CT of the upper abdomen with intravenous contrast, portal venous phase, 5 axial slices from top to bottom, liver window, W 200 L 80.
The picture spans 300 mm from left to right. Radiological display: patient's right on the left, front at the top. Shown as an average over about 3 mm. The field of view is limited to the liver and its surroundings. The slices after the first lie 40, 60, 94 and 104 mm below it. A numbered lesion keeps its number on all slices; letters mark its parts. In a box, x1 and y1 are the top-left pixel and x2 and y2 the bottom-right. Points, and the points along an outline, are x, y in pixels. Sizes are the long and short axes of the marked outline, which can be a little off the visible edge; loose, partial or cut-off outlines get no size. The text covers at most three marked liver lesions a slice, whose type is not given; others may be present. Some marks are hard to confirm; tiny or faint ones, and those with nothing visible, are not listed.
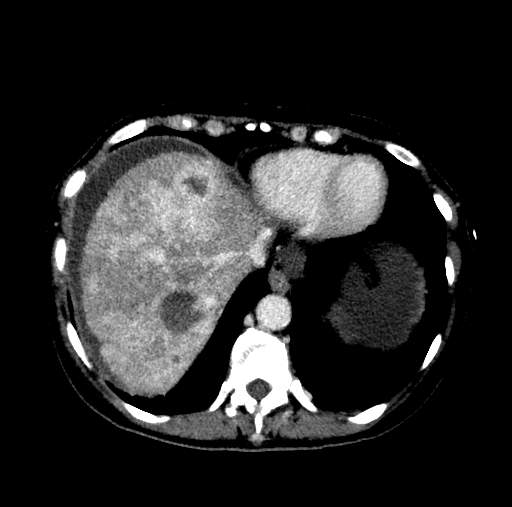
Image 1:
At least three marked liver lesions are seen on this slice. (1) Hypoattenuating, poorly enhancing lesion, 27 by 24 mm, mainly in the right lobe, within x1=160 y1=290 x2=202 y2=333. (2) Lobulated mildly hypoattenuating lesion in the liver, at (163, 172). (3) Poorly enhancing, hypoattenuating lesion, in the liver, at (198, 185). Lesion 1 measures about 45 HU against about 100 HU in the liver around it. Its margin is well defined.
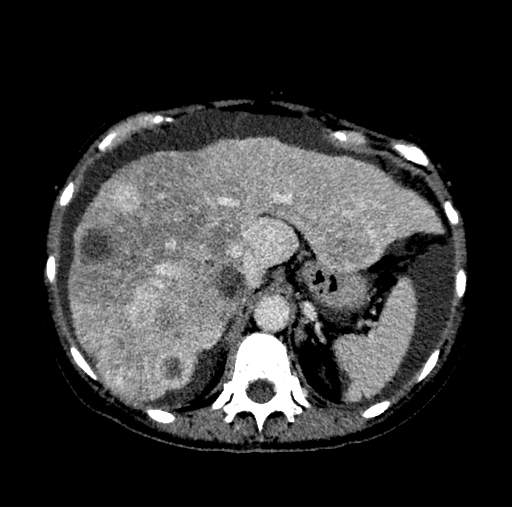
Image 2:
At least five marked liver lesions are seen on this slice. (4) Hypoattenuating lesion, in the right liver lobe, at (97, 247). (5) Slightly hypoattenuating lesion in the liver, at (347, 251). (6) Round hypoattenuating, poorly enhancing lesion, 22 by 19 mm, in the liver, within x1=212 y1=262 x2=245 y2=299.
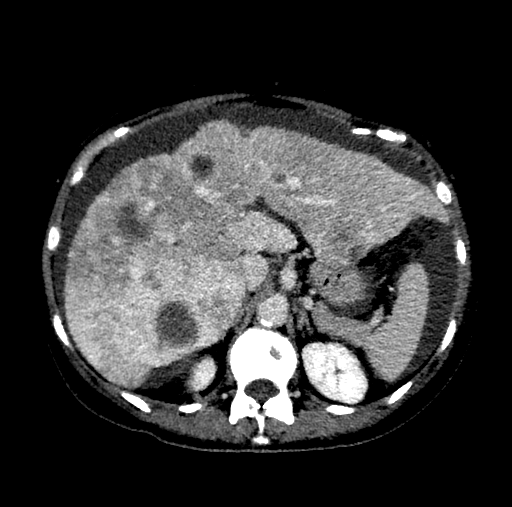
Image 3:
At least six marked liver lesions are seen on this slice. (7) 28 by 25 mm round hypoattenuating, poorly enhancing lesion mainly in the right lobe, within x1=156 y1=302 x2=197 y2=346. (8) Round poorly enhancing, hypoattenuating focal lesion, 25 by 21 mm, in the right lobe, within x1=111 y1=203 x2=149 y2=245. (5) Faintly hypoattenuating focal lesion mainly in the left lobe, at (344, 243). Lesion 7 is hypoattenuating to the liver parenchyma by about 75 HU (45 versus 120 HU).
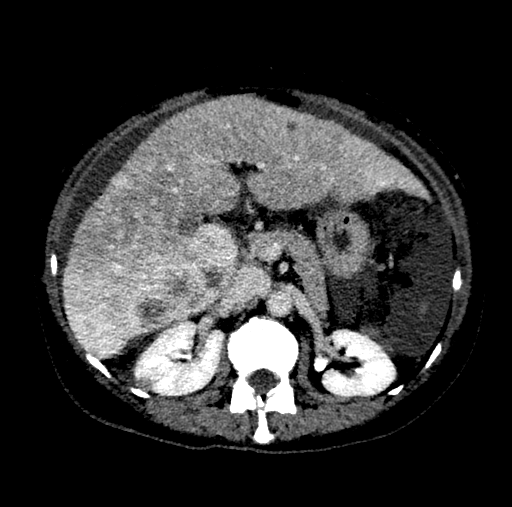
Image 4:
This slice shows four marked areas, which belong to three liver lesions. (9a) Hypoattenuating part in the right liver lobe, at (153, 311). (10) Poorly enhancing, hypoattenuating lesion, in the liver, at (186, 227). (9b) 12 by 12 mm hypoattenuating, poorly enhancing part in the liver, within x1=203 y1=268 x2=222 y2=287. Part 9a is hypoattenuating to the liver parenchyma by about 40 HU (75 versus 115 HU). It shows heterogeneous contrast enhancement, from about 45 to 110 HU.
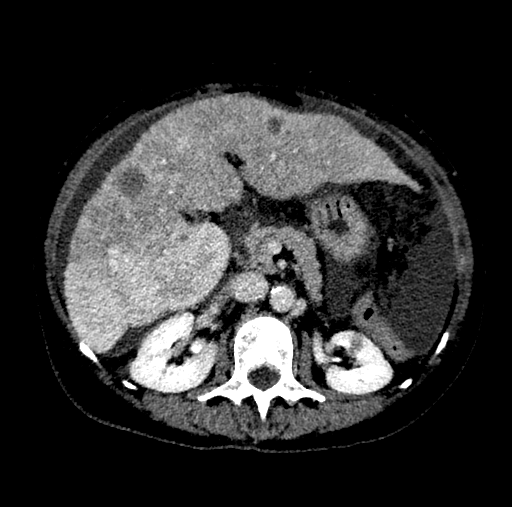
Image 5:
Three marked liver lesions are seen on this slice. (11) Rounded poorly enhancing, hypoattenuating lesion in the right lobe, at (131, 182). It is larger on the slices below. (9) Hypoattenuating focal lesion, in the right liver lobe, at (177, 288). This slice passes near its lower end. (12) Hypoattenuating lesion in the left liver lobe, at (275, 124). This slice passes near its upper end. Lesion 11 is hypoattenuating to the liver parenchyma by about 40 HU (55 versus 95 HU).
Impression: More than 15 liver lesions are marked in the scan in both lobes.